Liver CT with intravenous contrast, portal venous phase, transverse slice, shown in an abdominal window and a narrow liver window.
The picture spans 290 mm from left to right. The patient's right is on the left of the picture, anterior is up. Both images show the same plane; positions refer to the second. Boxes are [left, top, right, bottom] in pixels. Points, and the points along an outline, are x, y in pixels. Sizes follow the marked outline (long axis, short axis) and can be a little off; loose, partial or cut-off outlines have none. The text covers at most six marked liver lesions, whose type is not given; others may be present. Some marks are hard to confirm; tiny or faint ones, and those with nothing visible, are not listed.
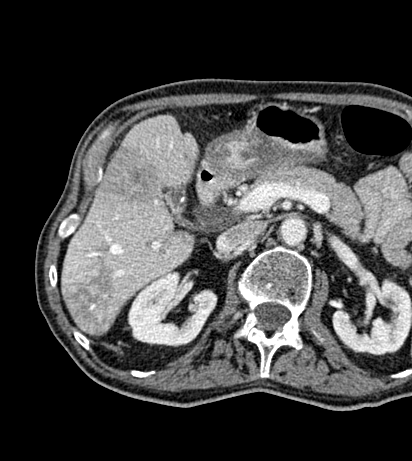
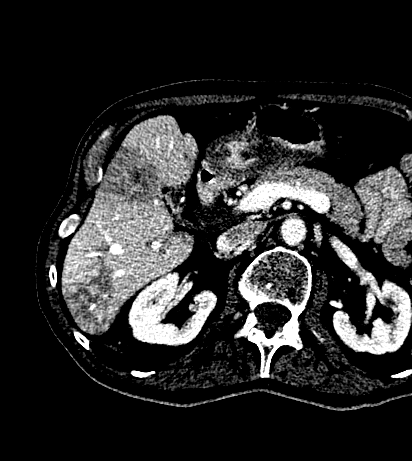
FINDINGS: Two focal liver lesions are marked on this slice. (1) 43 x 36 mm hypoattenuating lesion in the right hepatic lobe, within [104, 148, 160, 203]. (2) Hypoattenuating mass in the right hepatic lobe, toward the back, subcapsular, at (83, 300). Lesion 1 is hypoattenuating to the liver parenchyma by about 25 HU (90 versus 115 HU).
IMPRESSION: Multiple liver lesions in the right lobe.